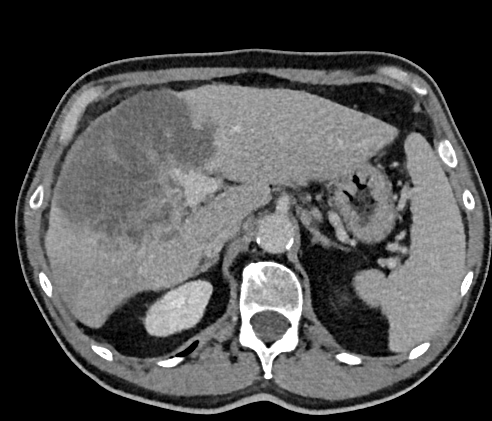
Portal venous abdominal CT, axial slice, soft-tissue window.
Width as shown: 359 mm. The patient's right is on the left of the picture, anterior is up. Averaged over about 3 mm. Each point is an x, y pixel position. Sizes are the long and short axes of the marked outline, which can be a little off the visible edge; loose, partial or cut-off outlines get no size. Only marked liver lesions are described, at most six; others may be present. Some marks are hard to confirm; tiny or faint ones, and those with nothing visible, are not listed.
Hypoattenuating, poorly enhancing lesion mainly in the right lobe, subcapsular, about 128 by 92 mm. It is hypoattenuating to the liver parenchyma by about 55 HU (35 versus 90 HU).